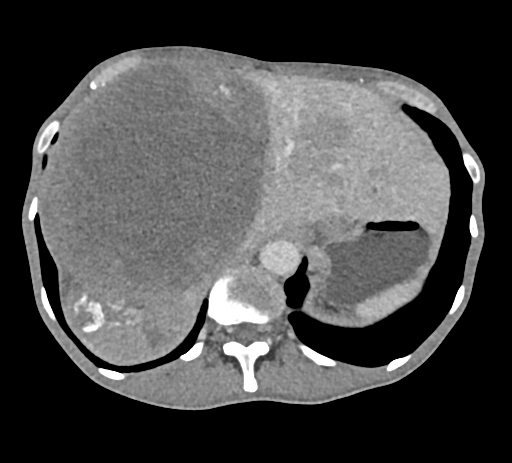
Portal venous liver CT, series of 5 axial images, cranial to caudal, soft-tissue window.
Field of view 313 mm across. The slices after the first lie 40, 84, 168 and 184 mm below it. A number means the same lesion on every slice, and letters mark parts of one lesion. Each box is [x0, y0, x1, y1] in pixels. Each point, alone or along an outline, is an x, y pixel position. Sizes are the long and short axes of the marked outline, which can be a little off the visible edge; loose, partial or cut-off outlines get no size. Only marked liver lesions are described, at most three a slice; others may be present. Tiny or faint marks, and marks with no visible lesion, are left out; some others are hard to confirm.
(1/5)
Two marked liver lesions are seen on this slice. (1) Hypoattenuating mass, 18.7 x 12.4 cm, in the liver, within [50, 62, 270, 352]. (2) Hypoattenuating mass in the left lobe, at (319, 137). Lesion 1 measures about 40 HU against about 100 HU in the liver around it. It is heterogeneous, ranging from about 20 to 80 HU.
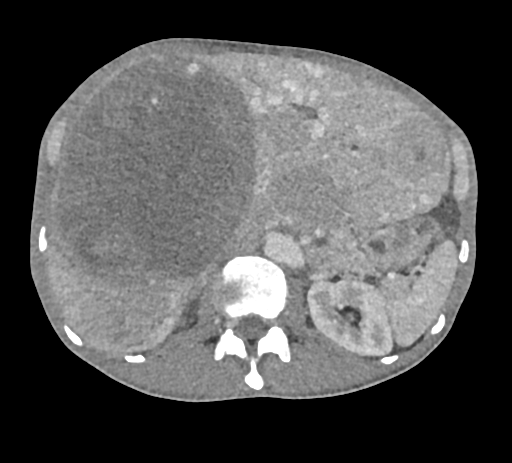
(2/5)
There are four marked areas on this slice; they are parts of two liver lesions. (1a) Large hypoattenuating part in the liver, at (155, 178). (1b) Lobulated hypoattenuating part in the liver, at (303, 192). (3) Hypoattenuating mass lesion in the left lobe, at (415, 148). Part 1a is hypoattenuating to the liver parenchyma by about 55 HU (40 versus 95 HU). It enhances only in part, measuring from about 20 to 75 HU.
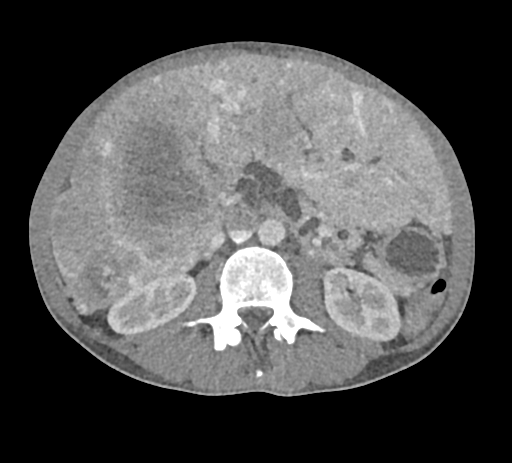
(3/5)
There are at least four marked areas on this slice; they are parts of at least three liver lesions. (1a) Large hypoattenuating part mainly in the right lobe, at (158, 184). It is larger on the slices above. (1b) Hypoattenuating part in the left hepatic lobe, at (274, 127). It is larger on the slices above. (4) Lesion, in the right liver lobe, at (103, 281). Part 1a's attenuation is about 60 HU; the adjacent liver is about 100 HU. It enhances only in part, measuring from about 30 to 95 HU.
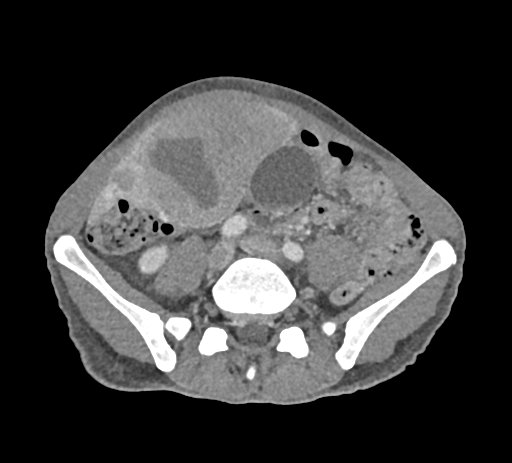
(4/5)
Two focal liver lesions are marked on this slice. (5) 9.7 x 7.3 cm hypoattenuating lesion in the liver, within [140, 99, 286, 227]. (6) Hypoattenuating focal lesion, 1.3 x 1.0 cm, in the right liver lobe, within [115, 172, 133, 191]. Lesion 5's attenuation is about 70 HU; the adjacent liver is about 90 HU. It is partially enhancing, ranging from about 30 to 95 HU.
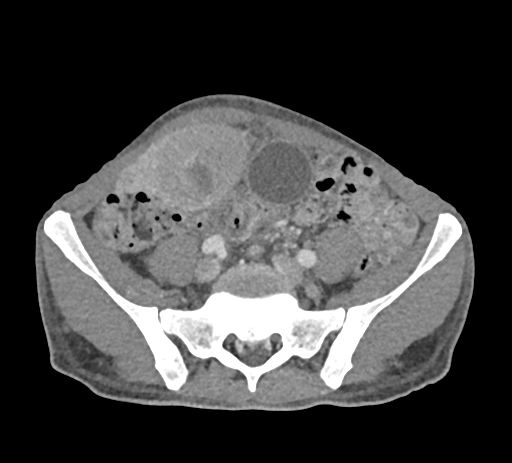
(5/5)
(5) Large lesion in the liver. It enhances unevenly, from about 50 to 100 HU. It lies at (200, 164).
Conclusion: Seven marked liver lesions are seen on these slices in both lobes.